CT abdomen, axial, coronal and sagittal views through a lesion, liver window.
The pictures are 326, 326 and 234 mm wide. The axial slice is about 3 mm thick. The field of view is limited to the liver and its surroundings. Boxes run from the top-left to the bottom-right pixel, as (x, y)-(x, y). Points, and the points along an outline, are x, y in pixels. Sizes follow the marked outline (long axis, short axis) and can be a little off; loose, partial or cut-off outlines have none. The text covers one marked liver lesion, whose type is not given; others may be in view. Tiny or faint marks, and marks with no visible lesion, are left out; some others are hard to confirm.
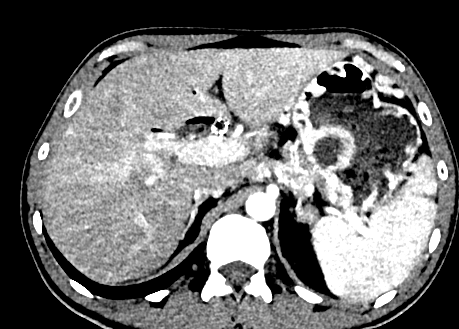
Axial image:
There is a slightly hypoattenuating focal lesion in the right hepatic lobe, anteriorly. It measures about 75 HU against about 90 HU in the liver around it. It lies at (114, 105).
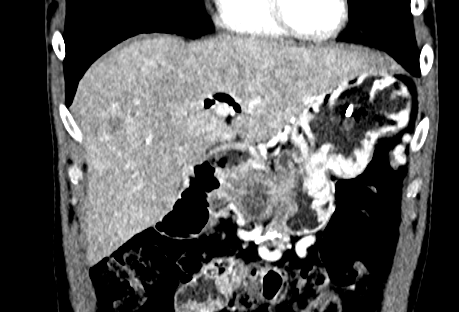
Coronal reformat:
Location on the image: (115, 125).
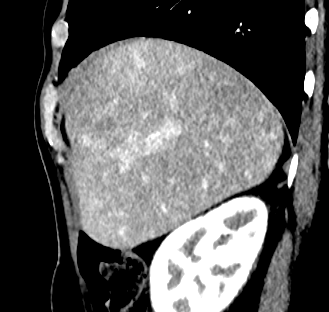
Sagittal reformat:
Position: (104, 128).
Conclusion: Slightly hypoattenuating focal lesion in the right hepatic lobe.